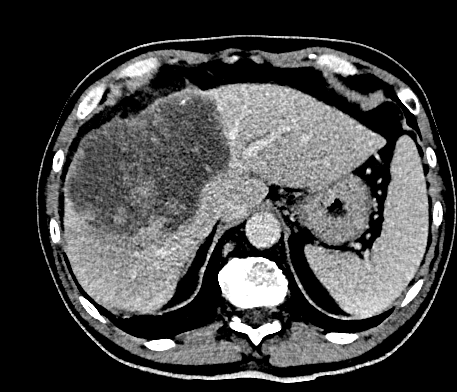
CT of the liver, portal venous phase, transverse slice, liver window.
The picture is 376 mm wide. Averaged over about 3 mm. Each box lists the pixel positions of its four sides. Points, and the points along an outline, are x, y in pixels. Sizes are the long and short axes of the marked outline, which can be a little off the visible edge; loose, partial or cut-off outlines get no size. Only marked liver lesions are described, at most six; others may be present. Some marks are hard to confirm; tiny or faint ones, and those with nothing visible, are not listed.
This slice shows a hypoattenuating, poorly enhancing lesion mainly in the right lobe, about 14.5 x 10.6 cm. It measures about 35 HU against about 80 HU in the liver around it. Its outline runs through (189, 95) (205, 97) (215, 103) (229, 148) (225, 170) (202, 187) (193, 219) (173, 232) (165, 232) (156, 225) (150, 225) (132, 236) (98, 232) (75, 210) (67, 195) (67, 182) (78, 161) (80, 149) (97, 129) (109, 122) (137, 122) (159, 102).